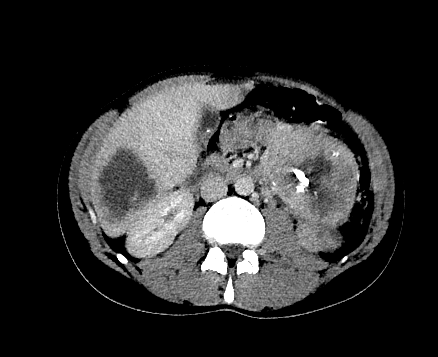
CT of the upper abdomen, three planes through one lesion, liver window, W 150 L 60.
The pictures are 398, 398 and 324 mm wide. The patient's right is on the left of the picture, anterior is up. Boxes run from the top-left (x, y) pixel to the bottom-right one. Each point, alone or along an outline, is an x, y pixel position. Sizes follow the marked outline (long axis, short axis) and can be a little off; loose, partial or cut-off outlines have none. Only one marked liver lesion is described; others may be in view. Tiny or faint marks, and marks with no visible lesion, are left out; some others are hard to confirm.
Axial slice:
This slice shows a hypoattenuating lesion in the right lobe, about 68 by 55 mm. It is hypoattenuating to the liver parenchyma by about 50 HU (30 versus 80 HU). Its edge follows 120,148 128,149 137,156 146,168 148,175 154,181 156,188 156,194 138,208 129,211 121,219 112,222 108,221 104,217 103,210 99,203 98,177 101,168 109,158.
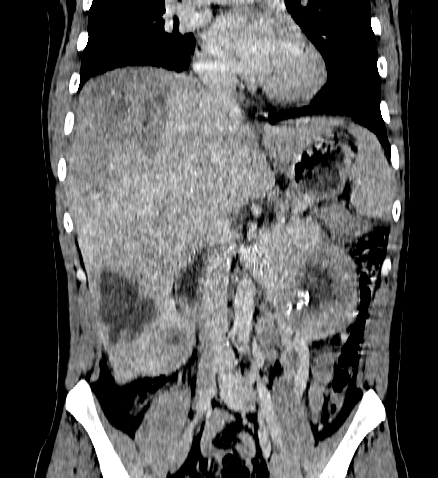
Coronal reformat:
68 by 55 mm. Its outline runs through 103,271 116,271 117,273 133,277 138,284 139,290 154,299 157,316 154,321 146,325 142,332 132,340 118,340 113,345 109,343 108,328 100,321 98,316 97,291 100,275.
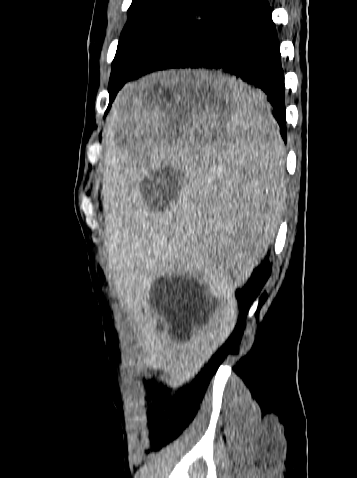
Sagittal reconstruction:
67 by 61 mm. Its edge follows 164,273 190,273 191,275 196,275 220,299 220,305 213,313 207,325 196,329 186,343 179,343 178,340 172,338 166,329 158,332 155,327 157,317 152,310 149,297 152,284 157,277.
IMPRESSION: The lesion spans 57 mm transverse, 68 mm anteroposterior and 68 mm craniocaudal, volume about 99 mL.